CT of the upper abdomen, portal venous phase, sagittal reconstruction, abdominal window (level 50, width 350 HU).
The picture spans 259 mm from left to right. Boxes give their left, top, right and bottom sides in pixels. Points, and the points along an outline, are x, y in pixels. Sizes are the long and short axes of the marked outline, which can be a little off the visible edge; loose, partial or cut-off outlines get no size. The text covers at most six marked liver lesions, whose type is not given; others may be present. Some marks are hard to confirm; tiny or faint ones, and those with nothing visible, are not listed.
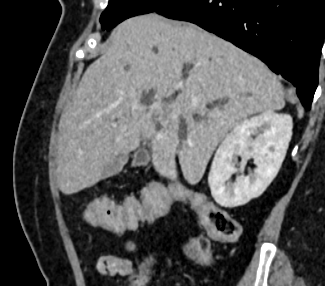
{"findings": "This plane shows a hypoattenuating, poorly enhancing lesion in the liver, subcapsular, about 23 by 11 mm.", "appearance": "It is hypoattenuating to the liver parenchyma by about 35 HU (55 versus 90 HU).", "position": "(117, 153) (123, 153) (125, 156) (122, 165) (117, 171) (107, 173) (106, 175) (104, 175) (102, 172) (102, 167) (104, 164) (109, 162).", "impression": "Hypoattenuating, poorly enhancing lesion in the liver, 2.3 cm on this plane."}